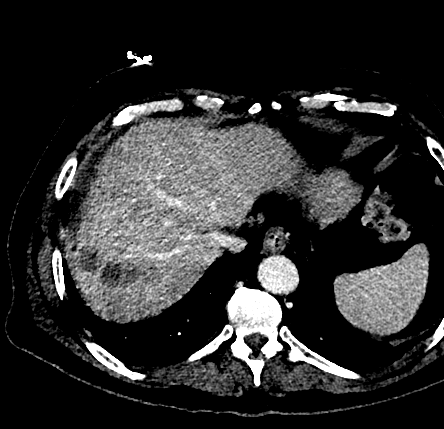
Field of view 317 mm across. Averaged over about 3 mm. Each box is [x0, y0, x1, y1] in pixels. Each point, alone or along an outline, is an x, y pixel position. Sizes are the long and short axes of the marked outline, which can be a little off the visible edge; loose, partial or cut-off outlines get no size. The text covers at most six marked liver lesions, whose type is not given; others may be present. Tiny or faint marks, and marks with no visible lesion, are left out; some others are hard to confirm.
CT abdomen with intravenous contrast, portal venous phase, transverse slice, liver window, W 160 L 80.
On this image: A poorly enhancing, hypoattenuating lesion is seen in the right hepatic lobe; it measures about 4.5 x 1.8 cm overall on this slice. Its attenuation is about 45 HU; the adjacent liver is about 85 HU. Its outline is notched, as when neighboring lesions touch. Its outline runs through 82,249 95,251 104,264 120,263 134,266 137,270 137,275 133,280 125,283 118,283 114,285 105,283 101,280 100,274 97,270 88,271 82,269 79,266 78,256.
Conclusion: Poorly enhancing, hypoattenuating lesion in the right hepatic lobe, up to 4.5 cm here.